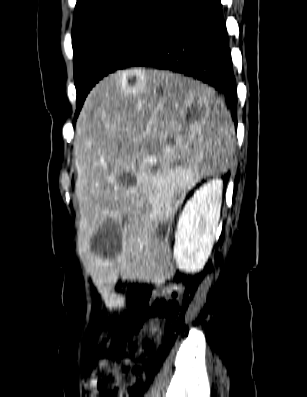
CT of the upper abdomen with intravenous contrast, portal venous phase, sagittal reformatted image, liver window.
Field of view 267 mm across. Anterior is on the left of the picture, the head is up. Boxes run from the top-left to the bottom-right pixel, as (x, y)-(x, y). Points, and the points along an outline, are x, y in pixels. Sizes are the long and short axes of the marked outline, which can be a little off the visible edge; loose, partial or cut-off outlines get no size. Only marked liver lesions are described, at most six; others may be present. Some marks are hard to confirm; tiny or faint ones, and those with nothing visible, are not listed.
- Findings: At least eight marked liver lesions are seen on this plane. (1) Hypoattenuating, poorly enhancing lesion, 42 x 28 mm, in the right liver lobe, toward the front, outline (108, 217) (126, 217) (126, 223) (121, 238) (121, 251) (119, 252) (119, 254) (115, 255) (115, 258) (101, 258) (101, 255) (94, 254) (91, 248) (91, 242) (92, 238) (94, 237) (95, 231) (97, 230) (97, 228) (100, 227) (100, 224) (103, 224) (104, 221) (108, 220). (2) Faintly hyperattenuating lesion, in the right lobe, at (133, 80). (3) Hyperattenuating lesion, in the right lobe, at (180, 172). Only its margin lies in this plane. (4) 19 x 14 mm hypoattenuating, poorly enhancing lesion in the right liver lobe, toward the back, outline (191, 104) (199, 104) (199, 106) (202, 107) (201, 120) (195, 120) (194, 123) (188, 123) (188, 121) (186, 120) (186, 114) (188, 113) (189, 107) (191, 106). (5) Poorly enhancing, hypoattenuating lesion, in the right lobe, at (123, 179). This plane passes near its edge. (6) Hypoattenuating, poorly enhancing lesion, 15 x 10 mm, in the right liver lobe, outline (162, 221) (164, 224) (167, 224) (165, 237) (156, 237) (155, 234) (156, 228) (158, 227) (158, 224) (162, 223).
- Appearance: Lesion 1's attenuation is about 50 HU; the adjacent liver is about 105 HU.
- Impression: Multiple liver lesions in the right lobe.